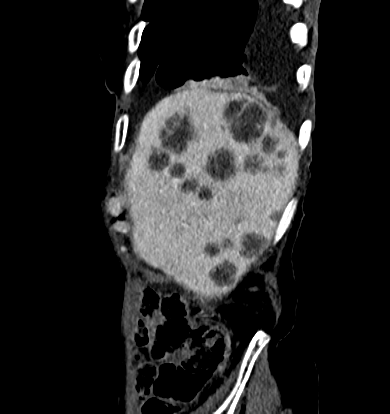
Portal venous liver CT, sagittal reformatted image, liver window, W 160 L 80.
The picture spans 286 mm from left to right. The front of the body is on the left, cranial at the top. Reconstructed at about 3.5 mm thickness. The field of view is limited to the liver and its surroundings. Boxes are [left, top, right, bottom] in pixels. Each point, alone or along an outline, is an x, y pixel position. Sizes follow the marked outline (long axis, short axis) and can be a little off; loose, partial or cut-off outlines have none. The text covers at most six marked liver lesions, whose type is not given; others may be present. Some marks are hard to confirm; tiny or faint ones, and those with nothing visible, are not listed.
FINDINGS: This plane shows five marked areas, which belong to three liver lesions. (1a) Large hypoattenuating part in the right liver lobe, at (249, 123). (2a) Lobulated poorly enhancing, hypoattenuating part in the right lobe, 4.6 x 1.9 cm overall, outline 244,233 257,233 258,235 263,236 265,239 263,250 258,256 243,257 235,247 225,250 219,256 209,256 205,253 204,248 207,243 218,243 223,239 230,239 235,243. (2b) 2.2 x 1.9 cm round poorly enhancing, hypoattenuating part in the right liver lobe, outline 221,259 228,259 235,265 235,278 234,282 230,286 217,286 211,279 210,272. (3) 0.9 cm hypoattenuating lesion in the right hepatic lobe, toward the back, outline 274,212 282,213 281,219 278,222 272,219 272,214. (1b) 0.6 cm hypoattenuating part in the right liver lobe, posteriorly, outline 278,165 280,165 282,168 279,172 275,168. Part 1a is hypoattenuating to the liver parenchyma by about 55 HU (45 versus 100 HU). It enhances only in part, measuring from about 30 to 85 HU. It may consist of adjoining lesions.
IMPRESSION: Multiple liver lesions in the right lobe. All are hypoattenuating to the liver.